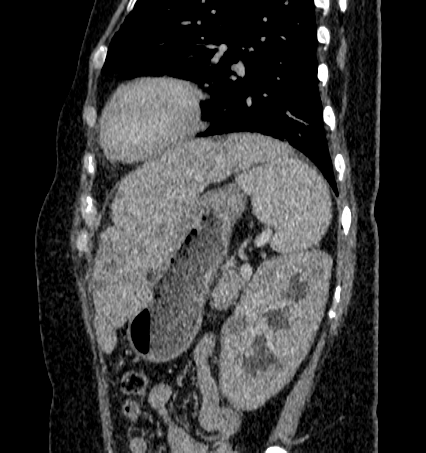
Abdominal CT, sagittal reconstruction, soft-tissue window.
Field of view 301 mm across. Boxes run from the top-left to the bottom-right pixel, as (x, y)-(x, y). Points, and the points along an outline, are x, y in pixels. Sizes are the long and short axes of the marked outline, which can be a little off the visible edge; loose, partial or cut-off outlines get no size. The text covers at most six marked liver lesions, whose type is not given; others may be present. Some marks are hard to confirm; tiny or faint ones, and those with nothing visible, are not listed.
{"findings": "At least two marked liver lesions are seen on this plane. (1) 10 by 9 mm rounded hypoattenuating lesion in the left lobe, within (104, 259)-(116, 271). (2) Hypoattenuating focal lesion in the left liver lobe, at (101, 284).", "appearance": "Lesion 1 measures about 30 HU against about 70 HU in the liver around it.", "impression": "Multiple liver lesions in the left lobe."}